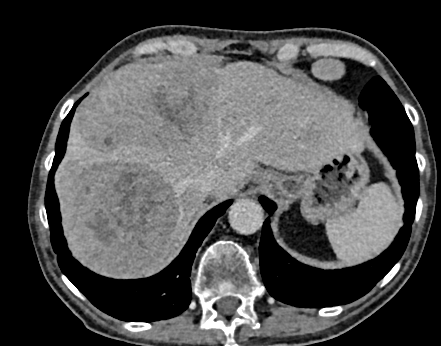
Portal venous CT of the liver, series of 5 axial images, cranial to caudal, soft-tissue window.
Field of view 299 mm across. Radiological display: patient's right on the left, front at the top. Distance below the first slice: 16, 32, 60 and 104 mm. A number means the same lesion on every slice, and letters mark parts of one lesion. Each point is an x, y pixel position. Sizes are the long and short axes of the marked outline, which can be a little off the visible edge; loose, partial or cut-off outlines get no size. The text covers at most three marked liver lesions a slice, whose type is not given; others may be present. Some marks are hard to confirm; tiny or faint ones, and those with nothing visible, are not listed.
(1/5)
This slice shows at least three marked areas, which belong to at least two liver lesions. (1a) Large hypoattenuating part in the liver, at (166, 114). (1b) Large lobulated hypoattenuating part, mostly in the right hepatic lobe, at (126, 199). (2) Rounded hypoattenuating lesion, in the left lobe, at (311, 137). It is larger on the slices below. Part 1a's attenuation is about 75 HU; the adjacent liver is about 95 HU.
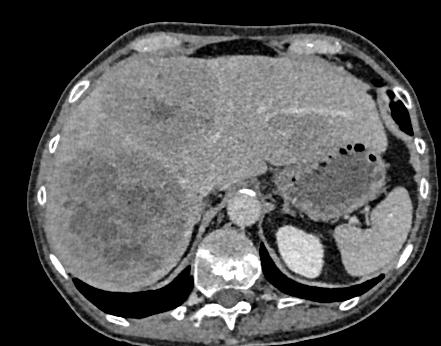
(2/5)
There are at least three marked areas on this slice; they are parts of at least two liver lesions. (1a) 96 by 86 mm rounded hypoattenuating, poorly enhancing part mostly in the right hepatic lobe, at (126, 214). (1b) 88 by 69 mm mildly hypoattenuating part in the liver, at (169, 105). (2) 46 by 33 mm hypoattenuating lesion in the left lobe, at (310, 135). Part 1a measures about 50 HU against about 85 HU in the liver around it.
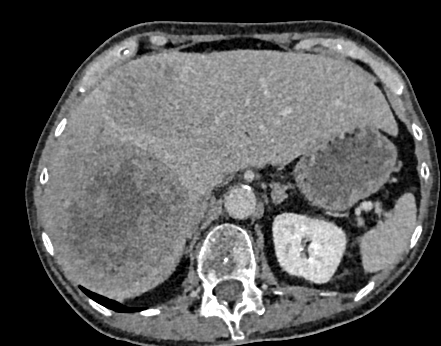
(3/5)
This slice shows four marked areas, which belong to three liver lesions. (1a) 102 by 92 mm round hypoattenuating part mainly in the right lobe, at (122, 211). (1b) Large hypoattenuating part in the liver, at (147, 100). (3) Hypoattenuating lesion, in the left liver lobe, at (366, 97). Part 1a is hypoattenuating to the liver parenchyma by about 35 HU (50 versus 85 HU). It enhances only in part, measuring from about 15 to 75 HU.
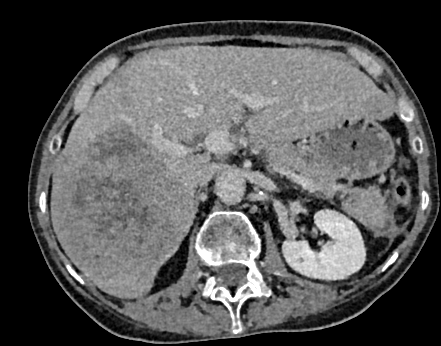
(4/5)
(1) There is a hypoattenuating lesion mainly in the right lobe, measuring about 105 by 83 mm. It measures about 60 HU against about 90 HU in the liver around it. It enhances only in part, measuring from about 25 to 80 HU.
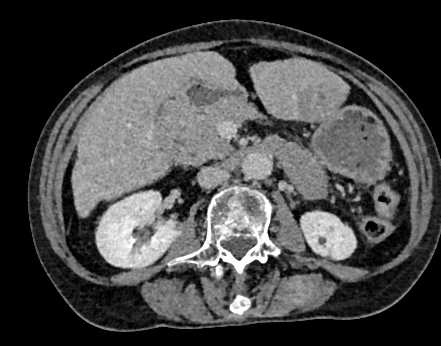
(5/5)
(4) This slice shows a hypoattenuating mass in the left lobe, about 32 by 25 mm. Its attenuation is about 75 HU; the adjacent liver is about 95 HU.
IMPRESSION: These slices show five marked liver lesions in both lobes.